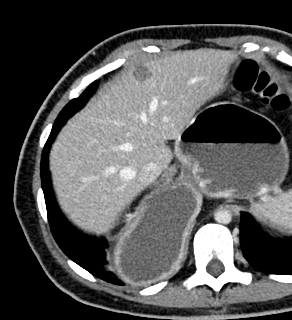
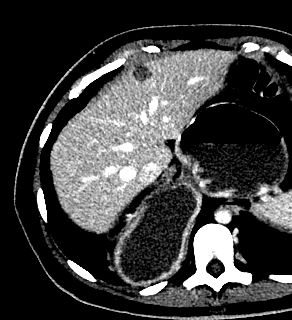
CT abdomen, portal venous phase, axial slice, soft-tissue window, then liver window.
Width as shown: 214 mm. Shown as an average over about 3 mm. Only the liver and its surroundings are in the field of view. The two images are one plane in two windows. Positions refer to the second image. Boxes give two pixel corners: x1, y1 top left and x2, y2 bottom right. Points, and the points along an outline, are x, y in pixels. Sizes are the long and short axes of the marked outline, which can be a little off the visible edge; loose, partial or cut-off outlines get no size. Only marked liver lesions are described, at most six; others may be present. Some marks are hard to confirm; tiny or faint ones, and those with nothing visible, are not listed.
On this image: Round poorly enhancing, hypoattenuating focal lesion in the liver, about 1.4 x 1.2 cm. It is hypoattenuating to the liver parenchyma by about 55 HU (55 versus 110 HU). Outline: 136,65 145,66 149,70 150,75 142,81 137,80 132,73.
Summary: Round poorly enhancing, hypoattenuating focal lesion in the liver, 1.4 cm on this slice.